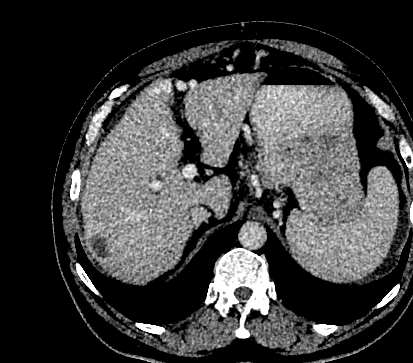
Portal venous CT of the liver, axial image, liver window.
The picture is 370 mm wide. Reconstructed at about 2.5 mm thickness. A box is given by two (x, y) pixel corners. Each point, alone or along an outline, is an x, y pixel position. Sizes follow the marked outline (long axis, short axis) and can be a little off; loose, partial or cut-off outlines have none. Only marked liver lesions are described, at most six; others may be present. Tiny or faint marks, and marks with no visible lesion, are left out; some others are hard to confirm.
Description: This slice shows an oval hypoattenuating, poorly enhancing lesion in the liver, about 21 by 15 mm. It is hypoattenuating to the liver parenchyma by about 45 HU (35 versus 80 HU). Its bounding box is (91, 235)-(108, 257).
Summary: Oval hypoattenuating, poorly enhancing lesion in the liver, 2.1 cm on this slice.